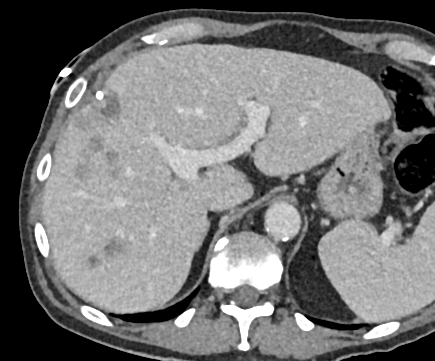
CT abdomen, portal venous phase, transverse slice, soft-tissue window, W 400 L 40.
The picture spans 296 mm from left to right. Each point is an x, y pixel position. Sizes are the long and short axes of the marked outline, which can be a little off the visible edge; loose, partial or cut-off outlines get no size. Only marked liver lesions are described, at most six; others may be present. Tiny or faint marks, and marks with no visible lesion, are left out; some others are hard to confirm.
Findings: This slice shows four marked areas, which belong to three liver lesions. (1) Hypoattenuating mass lesion in the right lobe, at (83, 171). It is larger on the slices below. (2) Poorly enhancing, hypoattenuating mass, in the right lobe, anteriorly, at (109, 110). (3a) Poorly enhancing, hypoattenuating part in the right hepatic lobe, posteriorly, at (114, 247). This slice passes near its lower end. (3b) Hypoattenuating part in the right liver lobe, toward the back, at (92, 261). It is larger on the slices above. Lesion 1 is hypoattenuating to the liver parenchyma by about 35 HU (75 versus 110 HU). It could be a cluster of lesions or two adjacent lesions that have merged.
Conclusion: Multiple liver lesions in the right lobe. All are hypoattenuating to the liver.